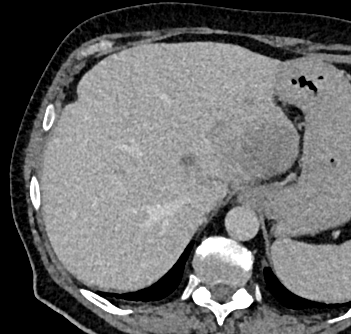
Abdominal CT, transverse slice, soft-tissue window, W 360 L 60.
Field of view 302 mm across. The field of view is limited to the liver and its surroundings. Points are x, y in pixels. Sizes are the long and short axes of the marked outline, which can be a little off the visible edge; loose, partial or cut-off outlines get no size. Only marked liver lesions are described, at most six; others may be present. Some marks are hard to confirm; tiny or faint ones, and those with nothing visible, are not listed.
- Findings: This slice shows three marked areas, which belong to two liver lesions. (1a) Hypoattenuating part, 80 x 51 mm, in the left hepatic lobe, at (255, 145). (2) Hypoattenuating lesion in the liver, at (189, 161). (1b) 12 x 10 mm hypoattenuating part in the left liver lobe, at (247, 102).
- Appearance: Part 1a is hypoattenuating to the liver parenchyma by about 25 HU (75 versus 100 HU).
- Impression: Multiple liver lesions, up to 8.0 cm here. All are hypoattenuating to the liver.